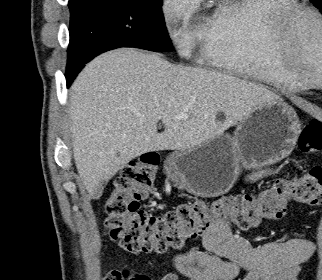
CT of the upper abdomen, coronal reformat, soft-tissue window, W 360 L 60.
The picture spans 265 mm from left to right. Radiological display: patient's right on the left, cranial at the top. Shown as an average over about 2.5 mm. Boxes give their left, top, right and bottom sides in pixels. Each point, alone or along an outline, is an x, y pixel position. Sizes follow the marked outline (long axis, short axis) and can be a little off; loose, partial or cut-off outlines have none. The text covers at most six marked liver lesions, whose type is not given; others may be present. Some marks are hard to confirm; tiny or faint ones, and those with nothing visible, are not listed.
FINDINGS: Two focal liver lesions are marked on this plane. (1) Hypoattenuating lesion, 10 x 9 mm, in the left liver lobe, outline (220, 111) (224, 112) (225, 119) (223, 121) (216, 121) (215, 119) (216, 114) (217, 112). (2) 4 mm hypoattenuating lesion in the liver, within left=116, top=152, right=119, bottom=156. Lesion 2 is too small to characterize. Lesion 1's attenuation is about 5 HU; the adjacent liver is about 105 HU. It is well defined.
Summary: Multiple liver lesions, up to 1.0 cm here.